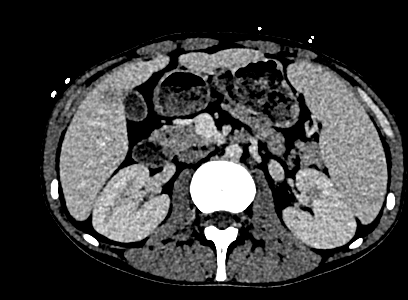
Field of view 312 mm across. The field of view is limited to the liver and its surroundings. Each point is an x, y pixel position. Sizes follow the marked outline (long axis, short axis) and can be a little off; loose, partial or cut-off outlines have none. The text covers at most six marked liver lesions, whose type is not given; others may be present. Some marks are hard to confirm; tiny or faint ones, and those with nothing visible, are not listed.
CT of the upper abdomen, axial image, narrow liver window (level 80, width 150 HU).
A round hypoattenuating lesion is seen in the right liver lobe, anteriorly; it measures about 1.4 x 1.2 cm on this slice. Its attenuation is about 75 HU; the adjacent liver is about 95 HU. Position: (109, 95).